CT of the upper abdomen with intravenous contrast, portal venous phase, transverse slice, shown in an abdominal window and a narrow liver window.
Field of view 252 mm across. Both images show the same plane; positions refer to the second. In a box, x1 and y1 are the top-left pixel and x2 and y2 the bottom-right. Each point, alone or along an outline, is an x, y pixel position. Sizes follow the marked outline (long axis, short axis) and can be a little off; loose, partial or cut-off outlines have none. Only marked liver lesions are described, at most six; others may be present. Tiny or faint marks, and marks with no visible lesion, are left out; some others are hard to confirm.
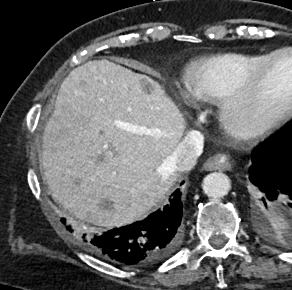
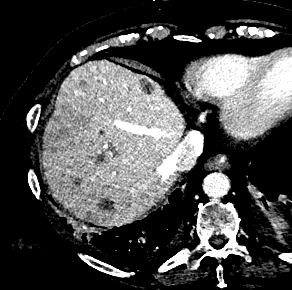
Findings: This slice shows at least five marked liver lesions. (1) Hypoattenuating, poorly enhancing focal lesion, 1.4 x 1.2 cm, in the right lobe, posteriorly, outline 104,198 107,198 113,202 113,208 111,210 105,211 99,208 98,203 101,199. (2) Ovoid hypoattenuating lesion, 1.5 x 1.1 cm, in the liver, outline 142,79 151,83 154,87 151,93 148,94 142,91 140,87 140,80. (3) Hypoattenuating lesion, 0.8 cm, in the right liver lobe, outline 99,154 104,155 104,159 102,161 97,160 97,156. (4) 0.6 cm hypoattenuating focal lesion in the right hepatic lobe, within x1=74 y1=179 x2=79 y2=185. (5) Hypoattenuating lesion, 0.4 cm, in the right liver lobe, within x1=100 y1=130 x2=103 y2=133. At this size, lesions 4 and 5 are too small to characterize. Lesion 1's attenuation is about 50 HU; the adjacent liver is about 105 HU. Its margin is well defined.
Summary: Multiple liver lesions, up to 1.5 cm here. All are hypoattenuating to the liver.